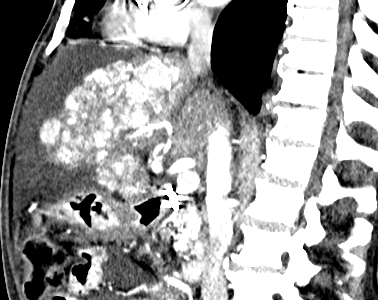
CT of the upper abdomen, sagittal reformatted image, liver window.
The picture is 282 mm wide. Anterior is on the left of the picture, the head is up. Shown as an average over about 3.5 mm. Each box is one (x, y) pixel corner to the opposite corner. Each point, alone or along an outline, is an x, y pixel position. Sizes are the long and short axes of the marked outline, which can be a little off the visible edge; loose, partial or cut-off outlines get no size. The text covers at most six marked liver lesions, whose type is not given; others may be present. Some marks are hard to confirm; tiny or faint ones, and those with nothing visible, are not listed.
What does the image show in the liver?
A large hyperattenuating mass lesion is seen in the left hepatic lobe.
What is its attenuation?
It measures about 85 HU against about 30 HU in the liver around it. Its attenuation is heterogeneous.
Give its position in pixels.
Position: (112, 124).